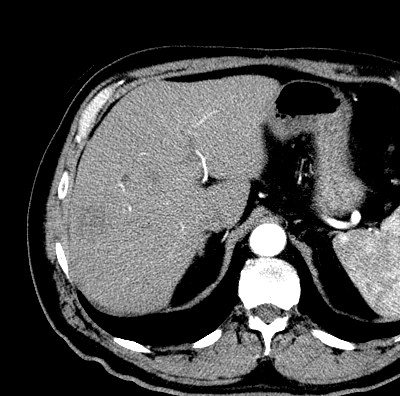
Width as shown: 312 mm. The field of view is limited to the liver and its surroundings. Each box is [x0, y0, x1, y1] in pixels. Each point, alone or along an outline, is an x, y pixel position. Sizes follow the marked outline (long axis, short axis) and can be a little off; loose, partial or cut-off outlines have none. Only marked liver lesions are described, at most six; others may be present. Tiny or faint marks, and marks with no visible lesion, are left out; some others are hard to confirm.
Liver CT, axial slice, narrow liver window (level 40, width 200 HU).
Two marked liver lesions are seen on this slice. (1) Faintly hypoattenuating lesion, 29 x 24 mm, in the right hepatic lobe, within [72, 206, 105, 238]. (2) Hypoattenuating lesion, 7 x 5 mm, in the right liver lobe, within [121, 175, 128, 181]. Lesion 2 is too small to characterize. Lesion 1's attenuation is about 50 HU; the adjacent liver is about 60 HU.